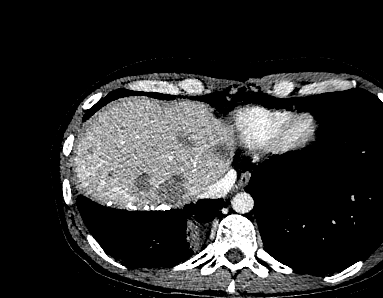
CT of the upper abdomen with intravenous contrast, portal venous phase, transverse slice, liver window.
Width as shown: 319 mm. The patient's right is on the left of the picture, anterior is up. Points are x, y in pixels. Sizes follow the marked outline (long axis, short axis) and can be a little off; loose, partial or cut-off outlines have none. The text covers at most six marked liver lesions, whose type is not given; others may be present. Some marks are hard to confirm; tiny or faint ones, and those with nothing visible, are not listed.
- Findings: Six focal liver lesions are marked on this slice. (1) 30 by 23 mm oval hypoattenuating lesion mainly in the right lobe, at (172, 190). (2) Poorly enhancing, hypoattenuating focal lesion, in the right lobe, toward the back, at (142, 183). It is larger on the slices below. (3) Hypoattenuating, poorly enhancing focal lesion, 16 by 13 mm, in the liver, at (221, 151). (4) 16 by 8 mm poorly enhancing, hypoattenuating lesion in the liver, at (182, 138). (5) 5 mm hypoattenuating lesion in the right lobe, at (90, 151). (6) Hypoattenuating lesion in the right lobe, at (110, 174). Lesion 5 is too small to characterize.
- Appearance: Lesion 1's attenuation is about 60 HU; the adjacent liver is about 90 HU.
- Impression: Six liver lesions, the largest 3.0 cm on this slice. All are hypoattenuating to the liver.